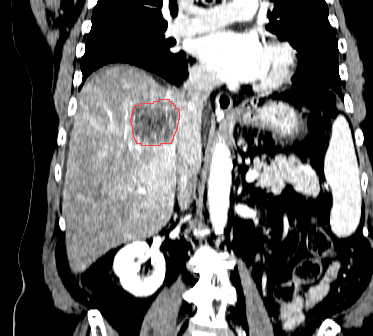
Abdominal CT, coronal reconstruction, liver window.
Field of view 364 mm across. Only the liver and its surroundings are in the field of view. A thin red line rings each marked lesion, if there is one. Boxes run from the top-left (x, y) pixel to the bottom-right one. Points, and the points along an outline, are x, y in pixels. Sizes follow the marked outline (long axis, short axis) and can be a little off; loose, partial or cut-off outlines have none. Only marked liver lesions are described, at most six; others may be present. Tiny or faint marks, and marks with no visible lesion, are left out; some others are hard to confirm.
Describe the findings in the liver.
There is a rounded hypoattenuating lesion mostly in the right hepatic lobe, measuring about 5.1 x 4.7 cm.
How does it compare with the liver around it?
It measures about 50 HU against about 90 HU in the liver around it. Its attenuation is heterogeneous, from about 25 to 80 HU.